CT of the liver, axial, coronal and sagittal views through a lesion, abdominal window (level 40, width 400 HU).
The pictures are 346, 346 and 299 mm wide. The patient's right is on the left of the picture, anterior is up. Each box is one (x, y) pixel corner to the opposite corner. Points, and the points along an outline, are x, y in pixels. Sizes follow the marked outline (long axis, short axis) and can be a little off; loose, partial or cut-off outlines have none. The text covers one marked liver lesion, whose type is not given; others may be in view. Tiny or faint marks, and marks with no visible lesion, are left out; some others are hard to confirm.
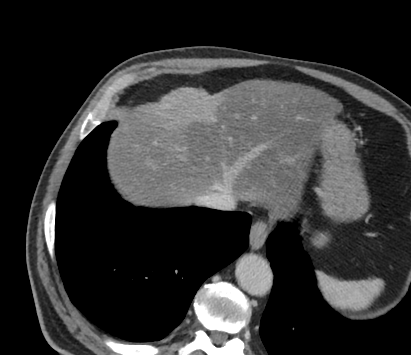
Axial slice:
This slice shows a lesion in the left lobe. Position: (203, 140).
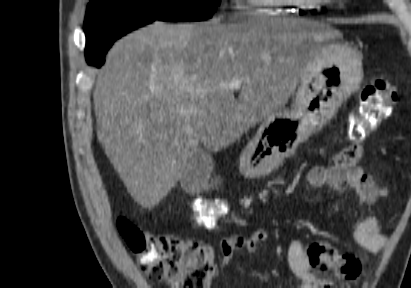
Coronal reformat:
Position: (203, 56).
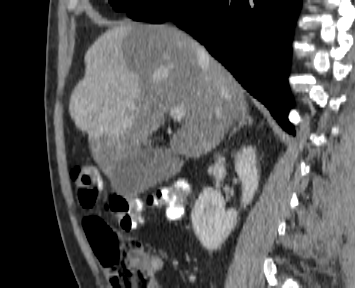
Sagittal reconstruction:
Location on the image: (141, 46).
IMPRESSION: Lesion in the left lobe.